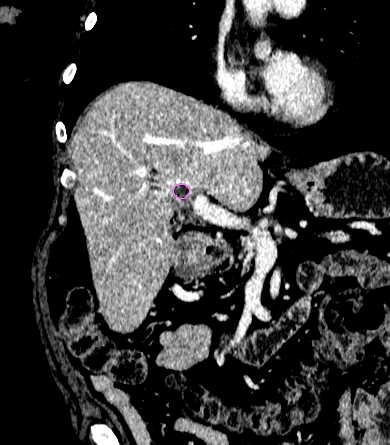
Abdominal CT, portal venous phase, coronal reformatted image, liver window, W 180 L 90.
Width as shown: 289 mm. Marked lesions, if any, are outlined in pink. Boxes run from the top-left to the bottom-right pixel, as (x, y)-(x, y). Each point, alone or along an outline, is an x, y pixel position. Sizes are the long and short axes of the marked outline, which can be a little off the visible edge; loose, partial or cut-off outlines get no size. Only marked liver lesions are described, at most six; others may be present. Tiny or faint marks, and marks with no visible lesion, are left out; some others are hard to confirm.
FINDINGS: A round hypoattenuating lesion is seen in the right lobe; it measures about 11 x 10 mm on this plane. Its attenuation is about 40 HU; the adjacent liver is about 115 HU. Its margin is well defined.
Impression: Round hypoattenuating lesion in the right lobe, up to 1.1 cm here.